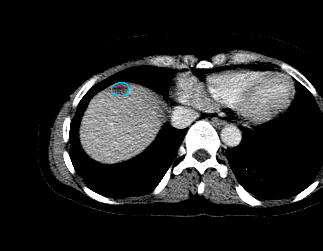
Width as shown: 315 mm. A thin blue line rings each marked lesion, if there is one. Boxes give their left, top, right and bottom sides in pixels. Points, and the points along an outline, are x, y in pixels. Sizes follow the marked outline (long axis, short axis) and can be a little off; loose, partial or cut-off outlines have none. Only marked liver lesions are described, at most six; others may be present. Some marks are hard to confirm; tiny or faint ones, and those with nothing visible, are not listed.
Portal venous CT of the liver, axial image, liver window.
Findings: There is an ovoid poorly enhancing, hypoattenuating lesion in the right liver lobe, anteriorly, abutting the liver capsule, measuring about 16 x 12 mm. Its attenuation is about 40 HU; the adjacent liver is about 95 HU.
Summary: Ovoid poorly enhancing, hypoattenuating lesion in the right liver lobe, up to 1.6 cm here.